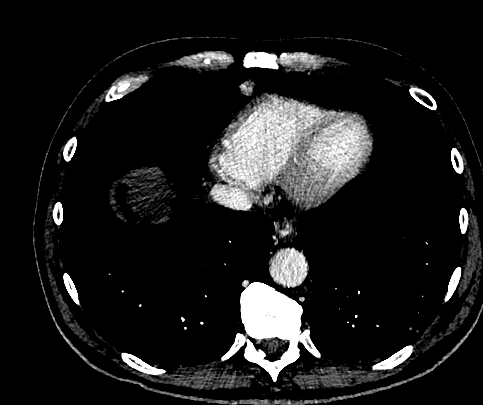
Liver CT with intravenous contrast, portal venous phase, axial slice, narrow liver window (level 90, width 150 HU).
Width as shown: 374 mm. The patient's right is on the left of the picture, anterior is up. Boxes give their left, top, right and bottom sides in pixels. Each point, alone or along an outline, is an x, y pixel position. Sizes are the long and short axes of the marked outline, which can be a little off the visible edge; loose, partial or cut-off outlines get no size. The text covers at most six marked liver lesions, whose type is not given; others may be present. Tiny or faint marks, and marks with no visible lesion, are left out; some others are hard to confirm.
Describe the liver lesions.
There is a mass in the right hepatic lobe, subcapsular. This slice passes near its upper end.
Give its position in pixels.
It lies at (149, 193).